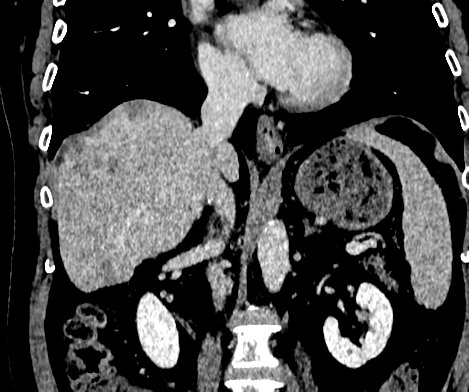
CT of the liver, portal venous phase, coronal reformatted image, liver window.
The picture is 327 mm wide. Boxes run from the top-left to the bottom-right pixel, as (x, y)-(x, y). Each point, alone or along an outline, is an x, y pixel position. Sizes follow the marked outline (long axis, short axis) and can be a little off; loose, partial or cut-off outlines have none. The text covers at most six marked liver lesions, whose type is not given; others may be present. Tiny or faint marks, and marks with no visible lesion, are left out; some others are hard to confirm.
- Findings: Four marked liver lesions are seen on this plane. (1) Hypoattenuating lesion, in the right hepatic lobe, at (75, 146). (2) Hypoattenuating lesion, 16 by 14 mm, in the right liver lobe, outline (103, 260) (110, 261) (115, 271) (114, 276) (109, 282) (100, 279) (95, 273) (96, 265). (3) 12 by 12 mm hypoattenuating lesion in the right liver lobe, outline (110, 159) (118, 159) (122, 163) (122, 170) (118, 173) (109, 173) (107, 170) (107, 162). (4) Hypoattenuating focal lesion, in the right liver lobe, at (135, 112).
- Appearance: Lesion 1's attenuation is about 65 HU; the adjacent liver is about 90 HU. It may consist of adjoining lesions.
- Impression: Multiple liver lesions in the right lobe. All are hypoattenuating to the liver.